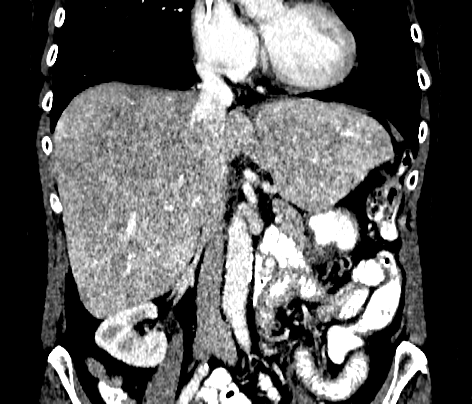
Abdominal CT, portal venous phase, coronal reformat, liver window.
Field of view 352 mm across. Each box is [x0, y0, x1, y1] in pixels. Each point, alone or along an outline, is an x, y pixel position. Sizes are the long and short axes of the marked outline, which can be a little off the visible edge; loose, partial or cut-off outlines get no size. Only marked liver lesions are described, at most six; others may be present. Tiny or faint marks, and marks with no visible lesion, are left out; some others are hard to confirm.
This plane shows a mildly hypoattenuating focal lesion in the right liver lobe, about 16 x 14 mm. Its attenuation is about 85 HU; the adjacent liver is about 100 HU. Location on the image: [110, 253, 127, 272].